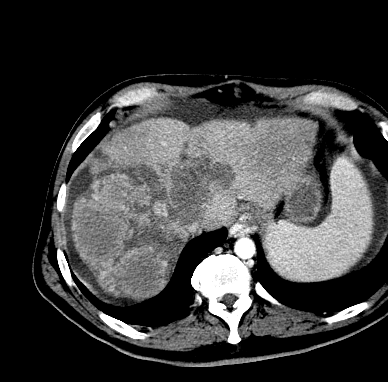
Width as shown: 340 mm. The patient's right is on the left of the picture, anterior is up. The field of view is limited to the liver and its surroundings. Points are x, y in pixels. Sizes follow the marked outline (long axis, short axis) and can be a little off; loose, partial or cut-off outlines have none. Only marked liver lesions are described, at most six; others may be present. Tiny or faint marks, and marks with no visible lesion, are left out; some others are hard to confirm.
CT of the liver, portal venous phase, axial image, narrow liver window (level 60, width 180 HU).
There is a large hypoattenuating mass in the liver. Its attenuation is about 55 HU; the adjacent liver is about 75 HU. It could be a cluster of lesions or two adjacent lesions that have merged. It lies at (195, 178).